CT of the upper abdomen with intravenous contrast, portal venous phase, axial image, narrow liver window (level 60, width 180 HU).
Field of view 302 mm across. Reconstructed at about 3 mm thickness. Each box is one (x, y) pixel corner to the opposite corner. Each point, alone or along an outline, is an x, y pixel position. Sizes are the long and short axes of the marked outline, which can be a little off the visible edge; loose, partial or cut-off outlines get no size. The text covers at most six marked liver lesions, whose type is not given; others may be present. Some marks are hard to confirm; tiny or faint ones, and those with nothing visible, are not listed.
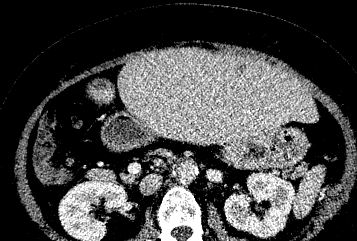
Findings: Two focal liver lesions are marked on this slice. (1) Hypoattenuating focal lesion in the liver, subcapsular, at (101, 84). (2) 7 mm hypoattenuating focal lesion in the liver, outline 240,64 244,65 244,68 242,71 239,71 237,69 237,67. Lesion 2 is too small to characterize. Lesion 1's attenuation is about 30 HU; the adjacent liver is about 90 HU.
Summary: Multiple liver lesions.